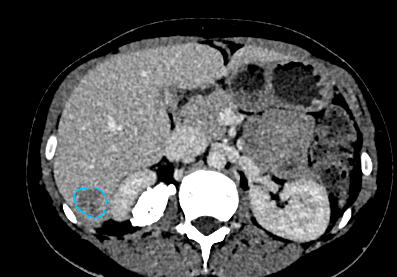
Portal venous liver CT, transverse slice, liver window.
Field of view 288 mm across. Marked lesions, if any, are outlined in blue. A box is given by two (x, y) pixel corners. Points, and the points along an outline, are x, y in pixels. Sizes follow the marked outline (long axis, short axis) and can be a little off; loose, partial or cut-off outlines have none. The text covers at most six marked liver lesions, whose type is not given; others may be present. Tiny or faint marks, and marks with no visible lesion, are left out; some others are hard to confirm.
Description: A hypoattenuating lesion is seen in the right lobe, posteriorly; it measures about 24 by 20 mm on this slice. It measures about 70 HU against about 95 HU in the liver around it.
Summary: Hypoattenuating lesion, 2.4 cm, in the right lobe.